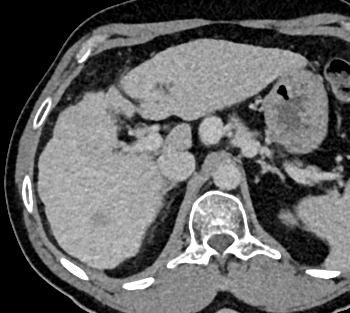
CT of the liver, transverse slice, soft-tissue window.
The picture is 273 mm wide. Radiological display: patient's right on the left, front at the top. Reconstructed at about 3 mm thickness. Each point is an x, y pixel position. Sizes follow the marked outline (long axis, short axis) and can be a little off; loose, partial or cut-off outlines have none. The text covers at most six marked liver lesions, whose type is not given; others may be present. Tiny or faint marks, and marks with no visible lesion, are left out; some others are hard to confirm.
- Findings: This slice shows an oval hypoattenuating lesion in the right lobe, toward the back. This slice passes near its upper end.
- Appearance: It measures about 85 HU against about 120 HU in the liver around it.
- Position: (98, 219).
- Impression: Oval hypoattenuating lesion in the right lobe on this slice.